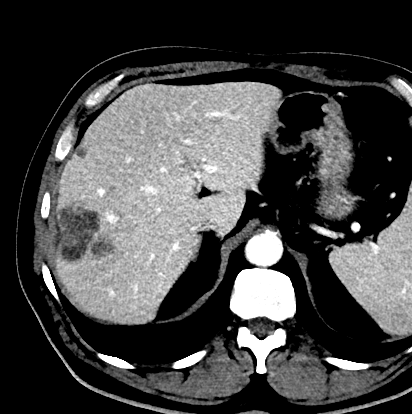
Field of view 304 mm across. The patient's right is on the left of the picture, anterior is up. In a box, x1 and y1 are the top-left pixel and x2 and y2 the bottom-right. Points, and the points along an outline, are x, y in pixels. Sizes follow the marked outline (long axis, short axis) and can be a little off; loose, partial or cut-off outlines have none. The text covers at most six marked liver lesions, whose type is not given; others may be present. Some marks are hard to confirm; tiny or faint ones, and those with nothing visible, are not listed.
Portal venous CT of the liver, transverse slice, liver window.
Two focal liver lesions are marked on this slice. (1) Hypoattenuating, poorly enhancing mass lesion, in the right hepatic lobe, at (75, 230). (2) 8 mm hypoattenuating lesion in the right lobe, anteriorly, outline 80,148 85,150 85,155 83,157 77,154 77,150. Lesion 2 is too small to characterize. Lesion 1 measures about 45 HU against about 95 HU in the liver around it.